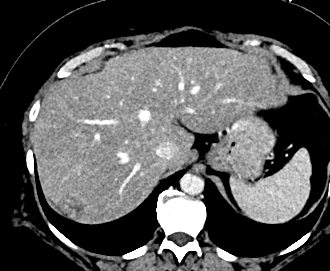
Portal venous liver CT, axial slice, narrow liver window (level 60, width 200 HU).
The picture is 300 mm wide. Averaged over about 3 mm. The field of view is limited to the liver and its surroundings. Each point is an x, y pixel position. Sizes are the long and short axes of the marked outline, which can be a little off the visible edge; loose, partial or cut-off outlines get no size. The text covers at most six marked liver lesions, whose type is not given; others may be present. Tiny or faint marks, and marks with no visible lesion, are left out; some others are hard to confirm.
There is a mildly hypoattenuating focal lesion in the right liver lobe, toward the back. It measures about 65 HU against about 75 HU in the liver around it. Position: (73, 204).